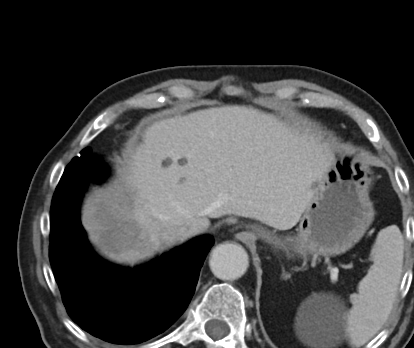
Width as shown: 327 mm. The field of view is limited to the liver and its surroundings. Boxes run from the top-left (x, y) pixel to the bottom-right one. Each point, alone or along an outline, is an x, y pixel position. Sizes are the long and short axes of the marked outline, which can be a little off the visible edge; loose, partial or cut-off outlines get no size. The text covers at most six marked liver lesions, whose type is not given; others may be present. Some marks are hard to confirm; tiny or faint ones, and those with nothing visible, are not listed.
Liver CT with intravenous contrast, portal venous phase, transverse slice, soft-tissue window, W 400 L 50.
Findings: Five focal liver lesions are marked on this slice. (1) Poorly enhancing, hypoattenuating lesion, in the liver, at (111, 210). (2) Hypoattenuating lesion, 10 by 7 mm, in the liver, within (161, 157) to (172, 167). (3) Hypoattenuating lesion, 8 mm, in the liver, within (177, 157) to (187, 165). (4) 7 by 5 mm hypoattenuating focal lesion in the liver, within (311, 182) to (318, 188). (5) 6 mm hypoattenuating lesion in the liver, within (179, 177) to (185, 182). At this size, lesions 3, 4 and 5 are too small to characterize. Lesion 1 measures about 50 HU against about 80 HU in the liver around it.
Impression: Multiple liver lesions. All are hypoattenuating to the liver.